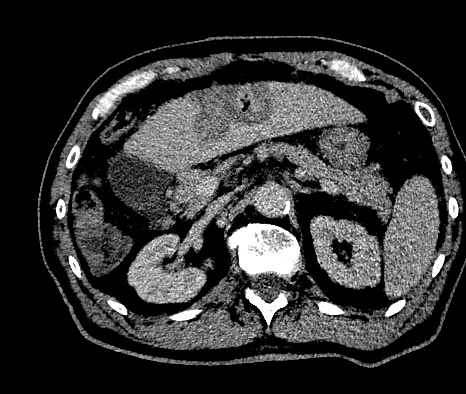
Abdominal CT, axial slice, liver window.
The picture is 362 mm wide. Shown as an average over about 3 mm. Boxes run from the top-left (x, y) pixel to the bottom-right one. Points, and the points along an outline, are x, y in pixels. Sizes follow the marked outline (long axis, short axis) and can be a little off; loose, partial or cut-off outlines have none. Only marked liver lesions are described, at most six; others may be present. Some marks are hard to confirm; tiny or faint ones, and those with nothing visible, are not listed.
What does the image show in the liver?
This slice shows a hypoattenuating mass lesion mostly in the left hepatic lobe, subcapsular, about 68 x 43 mm.
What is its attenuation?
It measures about 50 HU against about 75 HU in the liver around it.
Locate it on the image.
Its edge follows 254,81 265,82 271,92 270,98 272,111 266,120 260,123 252,124 231,124 225,136 218,140 203,140 194,131 193,123 195,116 198,112 198,107 190,99 192,93 197,91 209,90 221,84 246,83.